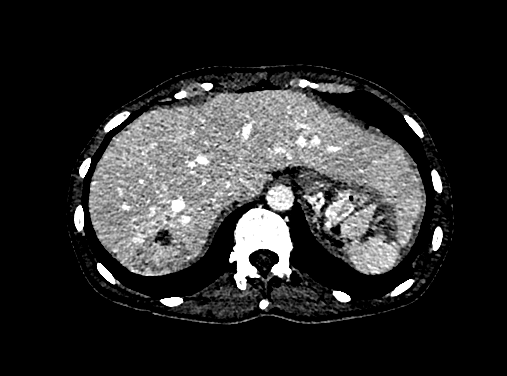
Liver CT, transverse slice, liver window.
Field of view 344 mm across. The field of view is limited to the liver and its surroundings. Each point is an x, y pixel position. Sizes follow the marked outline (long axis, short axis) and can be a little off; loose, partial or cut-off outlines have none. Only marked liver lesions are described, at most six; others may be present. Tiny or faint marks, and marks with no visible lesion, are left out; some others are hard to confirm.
Description: This slice shows a rounded hypoattenuating focal lesion in the right hepatic lobe, toward the back. It is larger on the slices above. It measures about 55 HU against about 140 HU in the liver around it. It is well circumscribed. It lies at (163, 238).
Impression: Rounded hypoattenuating focal lesion in the right hepatic lobe on this slice.